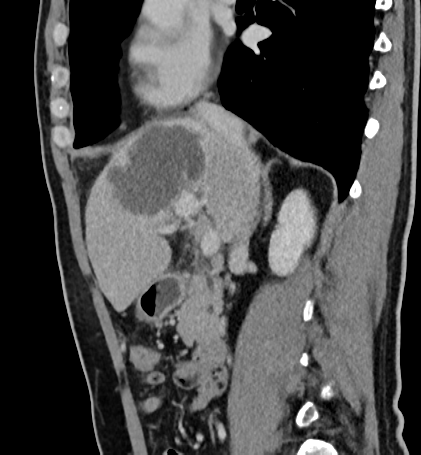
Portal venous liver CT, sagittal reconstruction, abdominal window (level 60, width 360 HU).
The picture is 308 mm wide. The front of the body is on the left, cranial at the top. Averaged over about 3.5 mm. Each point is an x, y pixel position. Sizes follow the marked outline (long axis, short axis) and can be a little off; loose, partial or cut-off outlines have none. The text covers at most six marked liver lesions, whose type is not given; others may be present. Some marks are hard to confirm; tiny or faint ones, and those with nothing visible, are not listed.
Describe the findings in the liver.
A hypoattenuating mass lesion is seen in the liver; it measures about 7.7 x 5.2 cm on this plane.
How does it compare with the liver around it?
Its attenuation is about 25 HU; the adjacent liver is about 95 HU.